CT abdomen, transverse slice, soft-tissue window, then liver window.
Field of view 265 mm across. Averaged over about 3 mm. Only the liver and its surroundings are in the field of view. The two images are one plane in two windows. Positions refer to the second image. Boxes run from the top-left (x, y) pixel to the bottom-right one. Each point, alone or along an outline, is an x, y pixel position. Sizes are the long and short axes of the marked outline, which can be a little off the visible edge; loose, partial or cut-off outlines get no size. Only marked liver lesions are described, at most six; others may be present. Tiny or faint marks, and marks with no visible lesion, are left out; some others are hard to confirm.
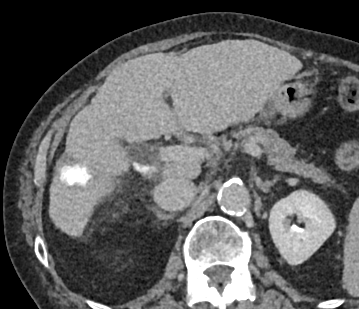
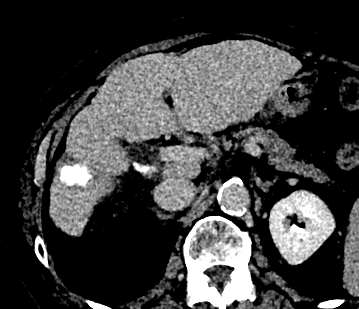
On this image: A markedly hyperattenuating focal lesion is seen in the right lobe; it measures about 2.4 x 1.6 cm on this slice. It is heterogeneous. It contains markedly hyperattenuating material (over 300 HU) at (72, 175). Its outline runs through 65,166 85,166 89,170 88,183 84,186 66,186 59,179 59,171.
Summary: Markedly hyperattenuating focal lesion in the right lobe, 2.4 cm on this slice.